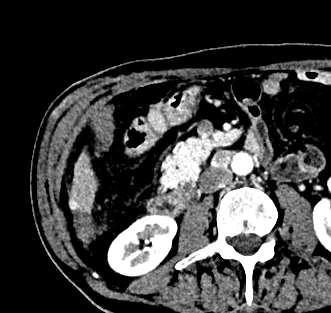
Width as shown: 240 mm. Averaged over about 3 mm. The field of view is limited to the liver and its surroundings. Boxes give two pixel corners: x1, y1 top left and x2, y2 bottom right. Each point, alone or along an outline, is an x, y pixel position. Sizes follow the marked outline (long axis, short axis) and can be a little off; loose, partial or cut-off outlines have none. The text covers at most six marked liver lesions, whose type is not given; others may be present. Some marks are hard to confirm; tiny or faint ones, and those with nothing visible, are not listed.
CT abdomen, transverse slice, narrow liver window (level 60, width 180 HU).
There is a hyperattenuating lesion in the right lobe. It is hyperattenuating to the liver parenchyma by about 45 HU (120 versus 75 HU). It lies at (75, 204).